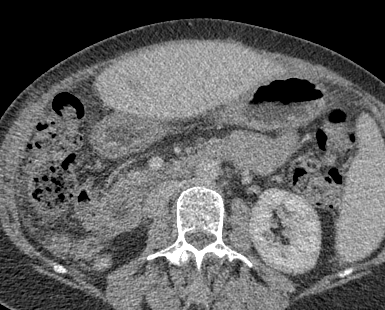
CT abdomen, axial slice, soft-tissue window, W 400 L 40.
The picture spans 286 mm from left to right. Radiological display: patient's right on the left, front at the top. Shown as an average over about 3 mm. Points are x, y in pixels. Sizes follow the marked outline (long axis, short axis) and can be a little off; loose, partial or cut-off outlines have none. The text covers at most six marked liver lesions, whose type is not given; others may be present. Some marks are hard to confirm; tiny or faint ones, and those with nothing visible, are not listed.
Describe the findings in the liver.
Hypoattenuating focal lesion in the liver, about 10 by 8 mm.
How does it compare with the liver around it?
It is hypoattenuating to the liver parenchyma by about 35 HU (60 versus 95 HU).
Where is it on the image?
Location on the image: (135, 85).